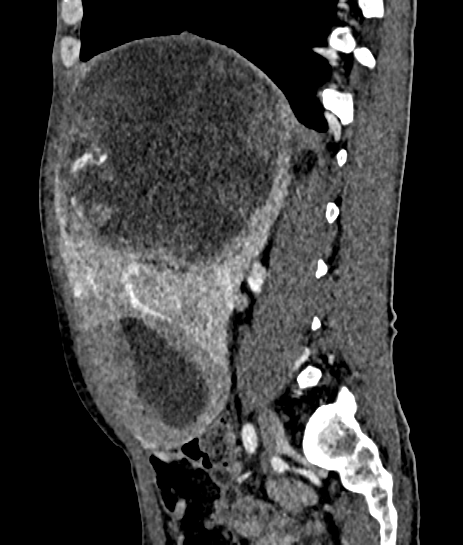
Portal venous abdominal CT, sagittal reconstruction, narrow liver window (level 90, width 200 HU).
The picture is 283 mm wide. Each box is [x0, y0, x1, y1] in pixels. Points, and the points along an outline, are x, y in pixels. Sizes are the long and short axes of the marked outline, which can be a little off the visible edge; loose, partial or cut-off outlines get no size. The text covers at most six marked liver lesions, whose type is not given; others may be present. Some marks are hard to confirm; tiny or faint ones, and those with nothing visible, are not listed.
Description: At least two marked liver lesions are seen on this plane. (1) Large hypoattenuating lesion, in the liver, abutting the liver capsule, at (179, 138). (2) Large lobulated hypoattenuating lesion, in the liver, at (165, 388). Lesion 1's attenuation is about 40 HU; the adjacent liver is about 105 HU. It is partially enhancing, ranging from about 20 to 70 HU.
Summary: Multiple liver lesions.